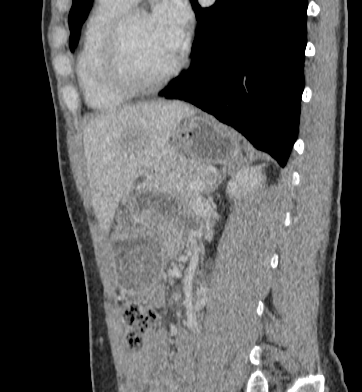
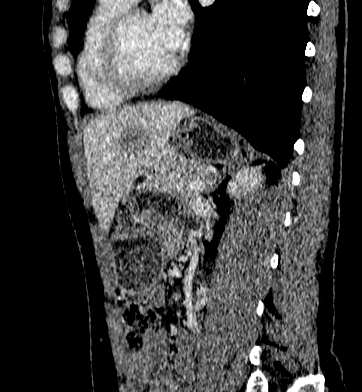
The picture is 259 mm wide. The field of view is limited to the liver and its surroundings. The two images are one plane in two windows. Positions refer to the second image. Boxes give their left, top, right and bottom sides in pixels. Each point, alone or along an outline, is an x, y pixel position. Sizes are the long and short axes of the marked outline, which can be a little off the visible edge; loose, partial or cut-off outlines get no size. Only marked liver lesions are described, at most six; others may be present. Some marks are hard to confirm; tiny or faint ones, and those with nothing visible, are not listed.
CT abdomen, portal venous phase, sagittal reformat, soft-tissue window, then liver window.
A hypoattenuating lesion is seen in the left hepatic lobe; it measures about 2.2 x 2.1 cm on this plane. It is hypoattenuating to the liver parenchyma by about 25 HU (75 versus 100 HU). Outline: (126, 127) (140, 127) (146, 130) (149, 139) (146, 147) (141, 152) (138, 152) (137, 154) (129, 154) (128, 152) (122, 150) (120, 147) (120, 135).